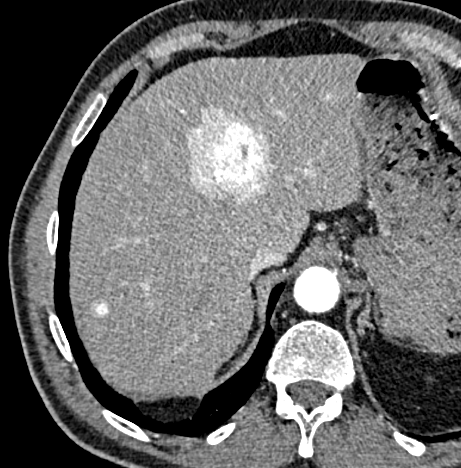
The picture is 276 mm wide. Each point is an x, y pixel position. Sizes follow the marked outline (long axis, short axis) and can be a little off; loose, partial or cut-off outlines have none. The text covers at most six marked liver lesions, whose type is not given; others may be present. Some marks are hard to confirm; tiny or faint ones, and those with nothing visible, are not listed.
CT of the liver, transverse slice, soft-tissue window.
On this image: Two focal liver lesions are marked on this slice. (1) Hyperattenuating mass, 57 x 47 mm, in the liver, at (227, 159). (2) Hyperattenuating lesion, in the right liver lobe, at (102, 310). Lesion 1 measures about 200 HU against about 90 HU in the liver around it. It is heterogeneous.
Conclusion: Multiple liver lesions, up to 5.7 cm here.